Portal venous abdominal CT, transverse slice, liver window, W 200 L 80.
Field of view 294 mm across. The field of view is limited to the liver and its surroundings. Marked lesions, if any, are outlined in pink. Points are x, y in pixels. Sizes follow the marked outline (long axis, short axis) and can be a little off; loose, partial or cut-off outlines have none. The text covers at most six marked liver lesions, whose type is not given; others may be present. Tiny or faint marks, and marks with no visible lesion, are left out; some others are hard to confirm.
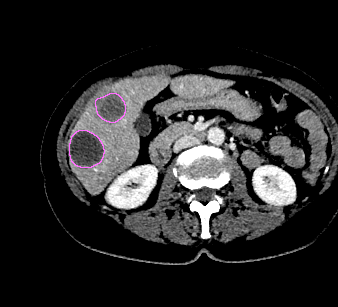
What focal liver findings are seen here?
Two marked liver lesions are seen on this slice. (1) 32 by 29 mm round hypoattenuating lesion in the right lobe, at (86, 150). (2) 26 by 24 mm round hypoattenuating, poorly enhancing lesion in the right liver lobe, anteriorly, at (111, 108).
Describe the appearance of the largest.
Lesion 1 measures about 30 HU against about 95 HU in the liver around it. It is well defined.